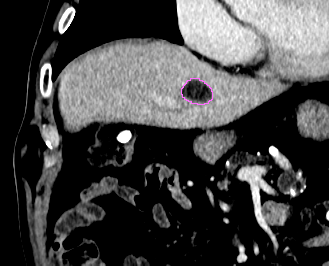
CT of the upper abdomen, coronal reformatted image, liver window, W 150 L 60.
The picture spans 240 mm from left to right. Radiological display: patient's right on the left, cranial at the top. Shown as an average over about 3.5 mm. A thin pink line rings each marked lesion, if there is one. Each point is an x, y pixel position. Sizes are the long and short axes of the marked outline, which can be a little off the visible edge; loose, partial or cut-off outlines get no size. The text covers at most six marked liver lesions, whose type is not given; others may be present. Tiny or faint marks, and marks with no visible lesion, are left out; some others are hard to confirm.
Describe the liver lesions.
Hypoattenuating lesion in the liver, about 22 by 17 mm.
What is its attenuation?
Its attenuation is about 5 HU; the adjacent liver is about 85 HU. It is well defined.